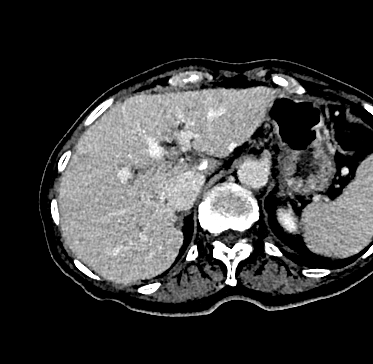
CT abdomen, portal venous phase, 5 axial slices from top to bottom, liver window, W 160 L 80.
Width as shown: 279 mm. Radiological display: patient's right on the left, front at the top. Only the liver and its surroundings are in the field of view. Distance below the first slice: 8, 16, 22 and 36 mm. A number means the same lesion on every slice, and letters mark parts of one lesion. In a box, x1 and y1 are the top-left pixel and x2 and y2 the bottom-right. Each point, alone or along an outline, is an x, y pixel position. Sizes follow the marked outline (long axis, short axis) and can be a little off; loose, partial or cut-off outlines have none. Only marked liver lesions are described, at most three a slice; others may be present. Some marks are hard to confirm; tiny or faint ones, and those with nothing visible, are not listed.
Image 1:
This slice shows two marked liver lesions. (1) Hypoattenuating lesion, 18 by 9 mm, in the liver, within x1=189 y1=154 x2=209 y2=170. (2) Hyperattenuating focal lesion in the liver, subcapsular, at (232, 148). Lesion 1's attenuation is about 75 HU; the adjacent liver is about 100 HU.
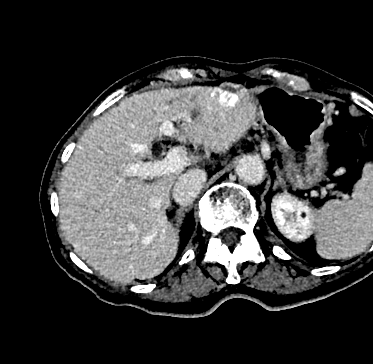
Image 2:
At least two marked liver lesions are seen on this slice. (3) Hyperattenuating lesion in the left liver lobe, abutting the liver capsule, at (229, 97). (4) 9 mm hypoattenuating focal lesion in the liver, within x1=190 y1=110 x2=200 y2=119. Lesion 4 is too small to characterize. Lesion 3 is hyperattenuating to the liver parenchyma by about 30 HU (135 versus 105 HU).
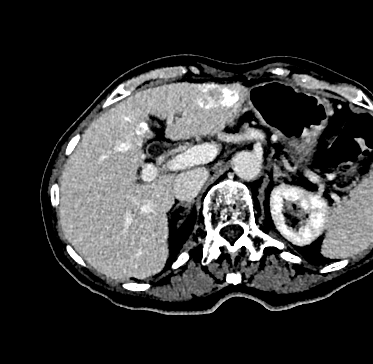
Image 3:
(3) An oval hyperattenuating lesion is seen mostly in the left hepatic lobe; it measures about 30 by 18 mm on this slice. It measures about 130 HU against about 105 HU in the liver around it. Its attenuation is heterogeneous. Position: x1=200 y1=84 x2=236 y2=106.
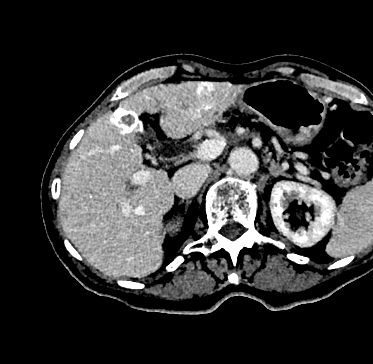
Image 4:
This slice shows two marked liver lesions. (5) Hypoattenuating lesion, in the right lobe, toward the front, at (122, 118). (3) Hyperattenuating lesion in the left liver lobe, at (204, 86). It is larger on the slices above.
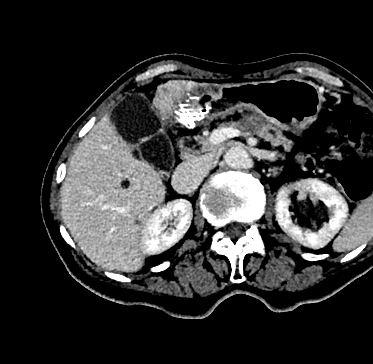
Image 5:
(6) There is a hypoattenuating lesion in the right hepatic lobe, measuring about 7 mm. It is too small to characterize. Position: x1=121 y1=180 x2=129 y2=188.
Conclusion: These slices show six marked liver lesions in both lobes.